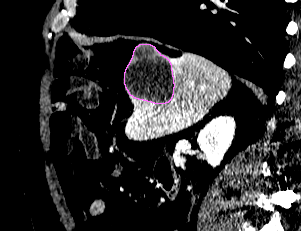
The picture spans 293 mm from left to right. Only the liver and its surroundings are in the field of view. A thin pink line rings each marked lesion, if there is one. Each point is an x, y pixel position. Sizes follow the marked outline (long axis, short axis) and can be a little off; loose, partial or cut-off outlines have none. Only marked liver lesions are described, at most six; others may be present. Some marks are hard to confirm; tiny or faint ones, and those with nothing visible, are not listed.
CT of the liver with intravenous contrast, portal venous phase, sagittal reformat, liver window, W 160 L 80.
FINDINGS: This plane shows a hypoattenuating lesion in the liver, abutting the liver capsule, about 61 x 48 mm. Its attenuation is about 30 HU; the adjacent liver is about 110 HU.
IMPRESSION: Hypoattenuating lesion in the liver, 6.1 cm on this plane.